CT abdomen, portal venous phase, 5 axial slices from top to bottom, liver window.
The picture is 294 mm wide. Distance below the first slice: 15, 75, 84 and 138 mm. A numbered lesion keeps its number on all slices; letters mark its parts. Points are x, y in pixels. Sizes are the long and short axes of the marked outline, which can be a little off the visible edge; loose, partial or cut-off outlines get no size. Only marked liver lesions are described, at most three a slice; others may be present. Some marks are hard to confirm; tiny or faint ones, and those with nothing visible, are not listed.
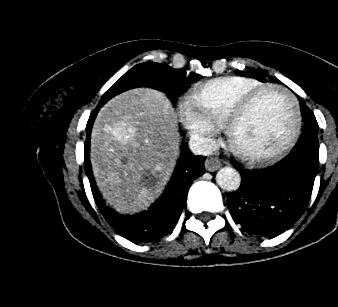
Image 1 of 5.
Two focal liver lesions are marked on this slice. (1) Hypoattenuating, poorly enhancing lesion in the right lobe, at (150, 180). It is larger on the slices below. (2) Hyperattenuating lesion, in the right hepatic lobe, at (124, 133). Lesion 1's attenuation is about 50 HU; the adjacent liver is about 85 HU.
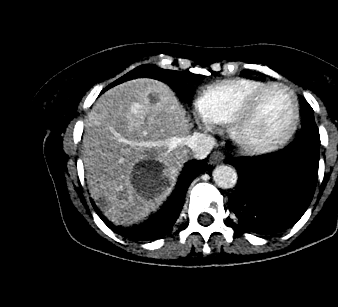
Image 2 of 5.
This slice shows at least three marked liver lesions. (1) Rounded hypoattenuating, poorly enhancing mass lesion, 39 by 36 mm, mainly in the right lobe, at (149, 180). (3) Hypoattenuating, poorly enhancing lesion, 10 by 9 mm, in the liver, at (153, 98). (4) Round poorly enhancing, hypoattenuating focal lesion, 10 by 9 mm, in the right liver lobe, toward the back, subcapsular, at (102, 202). Lesion 1 is hypoattenuating to the liver parenchyma by about 50 HU (35 versus 85 HU).
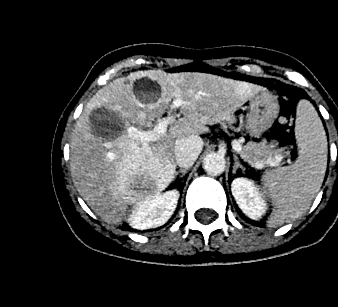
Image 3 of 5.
Three marked liver lesions are seen on this slice. (1) Mass lesion with heterogeneous contrast enhancement, mainly in the right lobe, at (146, 175). (5) Poorly enhancing, hypoattenuating mass, 34 by 27 mm, in the right lobe, at (106, 124). (6) 26 by 22 mm hypoattenuating lesion in the liver, at (147, 91). Lesion 1 ranges from about 80 to 145 HU.
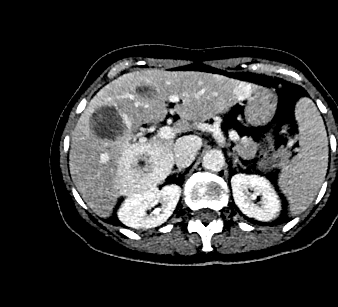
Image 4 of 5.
Four focal liver lesions are marked on this slice. (1) Heterogeneously enhancing lesion mainly in the right lobe, at (145, 166). (5) Poorly enhancing, hypoattenuating lesion, 32 by 30 mm, in the right lobe, at (106, 123). (6) Oval hypoattenuating, poorly enhancing focal lesion, 17 by 11 mm, in the liver, at (144, 91). Lesion 1 ranges from about 85 to 150 HU.
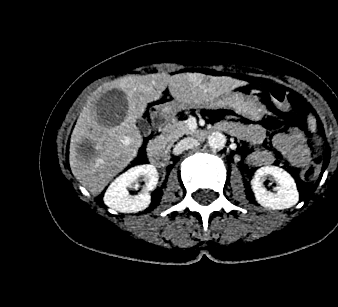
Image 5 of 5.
Two focal liver lesions are marked on this slice. (7) Hypoattenuating, poorly enhancing mass, 35 by 32 mm, in the right hepatic lobe, toward the front, at (110, 108). (8) 21 by 18 mm rounded hypoattenuating, poorly enhancing lesion in the right liver lobe, at (86, 150). Lesion 7 is hypoattenuating to the liver parenchyma by about 45 HU (50 versus 95 HU).
Impression: The scan holds more than 15 marked liver lesions in both lobes.